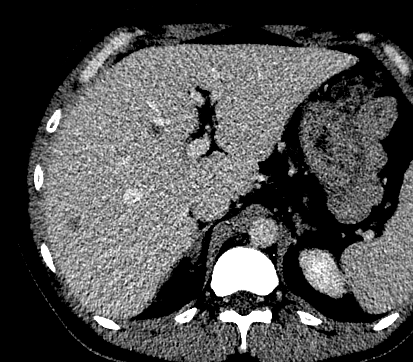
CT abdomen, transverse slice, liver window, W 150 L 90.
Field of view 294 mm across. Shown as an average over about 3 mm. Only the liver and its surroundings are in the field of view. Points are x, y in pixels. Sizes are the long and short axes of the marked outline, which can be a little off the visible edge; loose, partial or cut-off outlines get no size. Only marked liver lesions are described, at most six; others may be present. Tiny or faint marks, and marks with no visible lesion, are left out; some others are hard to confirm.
{"findings": "Two focal liver lesions are marked on this slice. (1) Hypoattenuating focal lesion, 1.0 x 0.9 cm, in the right lobe, at (73, 223). (2) 0.6 cm hypoattenuating focal lesion in the liver, at (156, 130). Lesion 2 is too small to characterize.", "appearance": "Lesion 1 is hypoattenuating to the liver parenchyma by about 25 HU (75 versus 100 HU).", "impression": "Multiple liver lesions, up to 1.0 cm here."}